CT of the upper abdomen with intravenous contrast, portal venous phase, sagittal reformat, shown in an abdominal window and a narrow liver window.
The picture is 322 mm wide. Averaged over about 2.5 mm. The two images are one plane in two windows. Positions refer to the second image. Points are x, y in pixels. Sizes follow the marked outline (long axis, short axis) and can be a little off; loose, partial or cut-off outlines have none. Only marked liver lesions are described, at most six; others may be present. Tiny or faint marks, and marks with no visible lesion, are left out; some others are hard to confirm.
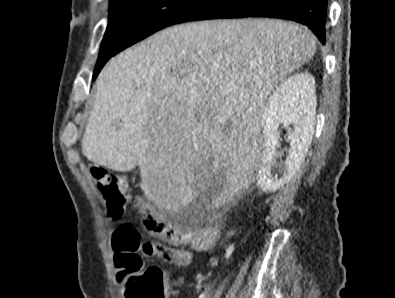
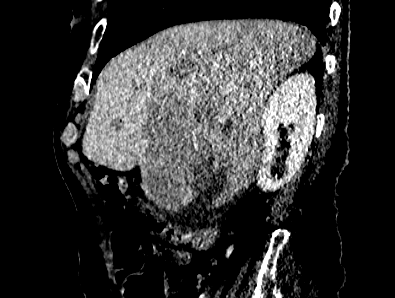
This plane shows at least three marked liver lesions. (1) Large hypoattenuating mass lesion in the right lobe, at (191, 165). (2) 22 by 16 mm oval hypoattenuating lesion in the right lobe, at (183, 67). (3) 12 by 10 mm hypoattenuating lesion in the liver, at (116, 124). Lesion 1 measures about 80 HU against about 110 HU in the liver around it. It is partially enhancing, ranging from about 25 to 110 HU. Its outline is notched, as when neighboring lesions touch.